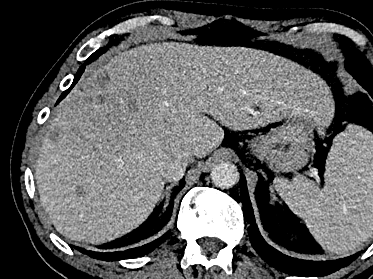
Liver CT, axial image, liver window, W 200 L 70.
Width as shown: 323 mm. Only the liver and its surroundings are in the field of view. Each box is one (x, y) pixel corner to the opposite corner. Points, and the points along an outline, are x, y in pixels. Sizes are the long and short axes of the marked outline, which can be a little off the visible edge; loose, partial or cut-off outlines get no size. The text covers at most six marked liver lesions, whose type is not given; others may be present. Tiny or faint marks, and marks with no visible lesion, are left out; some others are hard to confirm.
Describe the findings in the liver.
At least three marked liver lesions are seen on this slice. (1) Hypoattenuating focal lesion, 1.1 x 0.9 cm, in the right liver lobe, outline 52,129 56,129 58,131 58,137 56,140 52,140 49,137 49,132. (2) 0.9 cm hypoattenuating lesion in the right hepatic lobe, posteriorly, outline 77,186 81,186 83,188 84,193 82,195 78,195 76,193. (3) 0.6 cm hypoattenuating lesion in the left lobe, outline 255,106 258,106 259,110 255,110 254,109. Lesion 3 is too small to characterize.
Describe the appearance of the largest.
Lesion 1 measures about 60 HU against about 85 HU in the liver around it.